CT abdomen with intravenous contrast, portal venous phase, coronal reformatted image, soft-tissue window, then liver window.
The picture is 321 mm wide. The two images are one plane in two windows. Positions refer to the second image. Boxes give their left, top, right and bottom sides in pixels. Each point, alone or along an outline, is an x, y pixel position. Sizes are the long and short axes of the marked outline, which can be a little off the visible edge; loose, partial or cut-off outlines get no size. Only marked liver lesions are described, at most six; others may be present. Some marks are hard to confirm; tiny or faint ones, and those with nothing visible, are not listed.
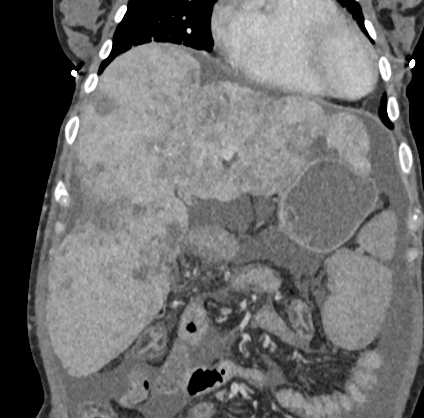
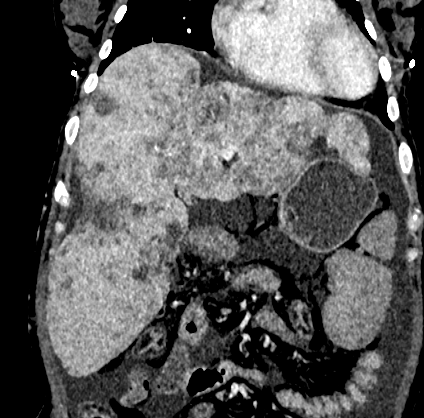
This plane shows at least eight marked areas, which belong to at least five liver lesions. (1a) Large hypoattenuating part, mainly in the left lobe, at (201, 106). (1b) Lobulated hypoattenuating part in the right lobe, at (102, 219). (2) Hypoattenuating lesion in the liver, 56 x 23 mm overall, outline (174, 219) (178, 220) (185, 228) (180, 246) (170, 253) (169, 258) (166, 261) (162, 271) (152, 272) (148, 280) (144, 283) (135, 280) (132, 276) (132, 272) (139, 266) (143, 260) (139, 252) (140, 249) (143, 245) (147, 243) (161, 243) (163, 235) (165, 233) (166, 223). (3) Hypoattenuating, poorly enhancing lesion, 23 x 18 mm, in the right liver lobe, within left=90, top=92, right=118, bottom=115. (4) Mildly hypoattenuating lesion, in the left lobe, at (352, 128). (1c) Hypoattenuating part in the liver, at (161, 144). Part 1a's attenuation is about 80 HU; the adjacent liver is about 100 HU. It could be a cluster of lesions or two adjacent lesions that have merged.